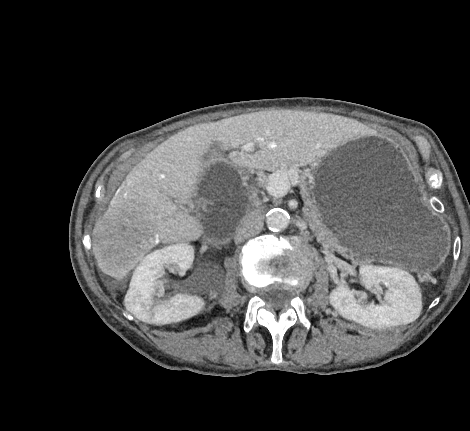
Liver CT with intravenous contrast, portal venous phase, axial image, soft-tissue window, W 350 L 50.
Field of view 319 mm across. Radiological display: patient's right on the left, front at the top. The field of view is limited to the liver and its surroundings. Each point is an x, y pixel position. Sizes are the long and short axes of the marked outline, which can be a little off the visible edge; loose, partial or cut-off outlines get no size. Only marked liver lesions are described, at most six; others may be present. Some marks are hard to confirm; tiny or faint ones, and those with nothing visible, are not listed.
An oval hypoattenuating lesion is seen in the right lobe; it measures about 45 x 35 mm on this slice. Its attenuation is about 80 HU; the adjacent liver is about 105 HU.